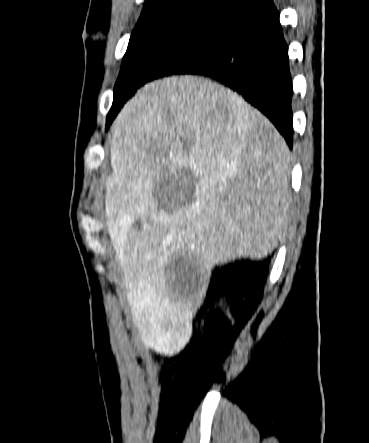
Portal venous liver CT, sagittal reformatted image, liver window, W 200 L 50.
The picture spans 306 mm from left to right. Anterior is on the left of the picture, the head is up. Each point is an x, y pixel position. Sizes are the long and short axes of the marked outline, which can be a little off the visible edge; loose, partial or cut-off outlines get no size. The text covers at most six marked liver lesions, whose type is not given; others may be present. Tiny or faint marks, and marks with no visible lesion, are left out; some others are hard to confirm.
On this image: Three marked liver lesions are seen on this plane. (1) Large lesion, in the right hepatic lobe, at (182, 133). (2) 47 x 34 mm ovoid hypoattenuating, poorly enhancing lesion in the right lobe, at (185, 273). (3) Hypoattenuating lesion, 10 x 8 mm, in the right hepatic lobe, at (138, 224).
Impression: Multiple liver lesions in the right lobe.